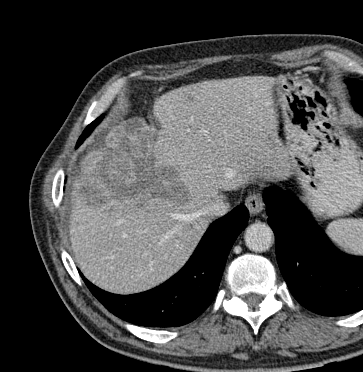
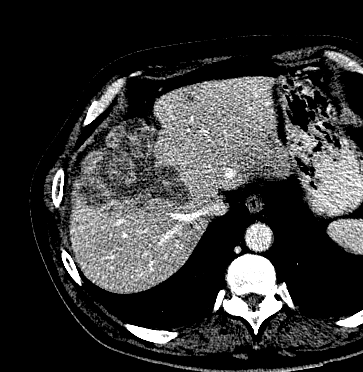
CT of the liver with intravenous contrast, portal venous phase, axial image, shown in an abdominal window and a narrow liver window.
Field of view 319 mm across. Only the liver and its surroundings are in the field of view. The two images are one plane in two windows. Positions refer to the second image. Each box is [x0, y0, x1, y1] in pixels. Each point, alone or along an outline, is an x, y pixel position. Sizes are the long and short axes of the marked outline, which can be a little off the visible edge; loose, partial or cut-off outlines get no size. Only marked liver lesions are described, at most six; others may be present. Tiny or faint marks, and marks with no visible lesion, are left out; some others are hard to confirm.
On this image: Two focal liver lesions are marked on this slice. (1) Large hypoattenuating, poorly enhancing mass mainly in the right lobe, at (129, 172). (2) Hypoattenuating lesion in the left hepatic lobe, at (189, 97). This slice passes near its upper end. Lesion 1 measures about 55 HU against about 90 HU in the liver around it. It may consist of adjoining lesions.
Impression: Multiple liver lesions in both lobes.